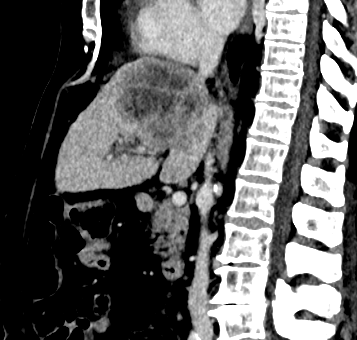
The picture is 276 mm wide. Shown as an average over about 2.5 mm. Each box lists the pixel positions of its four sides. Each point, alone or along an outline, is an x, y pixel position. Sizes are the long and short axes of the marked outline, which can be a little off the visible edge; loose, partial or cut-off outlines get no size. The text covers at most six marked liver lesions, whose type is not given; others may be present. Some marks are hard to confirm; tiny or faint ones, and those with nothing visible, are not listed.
Liver CT, sagittal reformatted image, liver window, W 180 L 70.
A hypoattenuating lesion is seen mainly in the left lobe; it measures about 7.8 x 6.2 cm on this plane. Its attenuation is about 55 HU; the adjacent liver is about 90 HU. Its attenuation is heterogeneous, from about 25 to 75 HU. It lies within left=118, top=59, right=206, bottom=150.